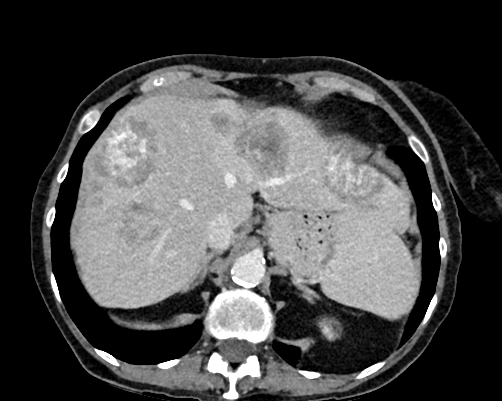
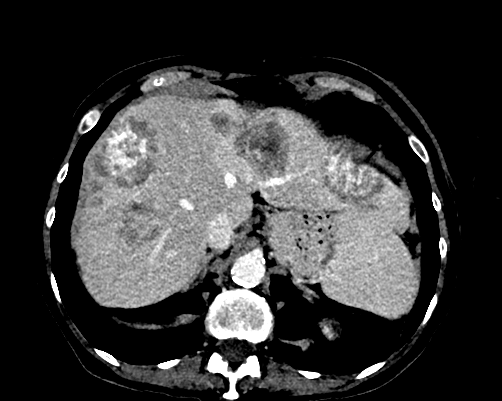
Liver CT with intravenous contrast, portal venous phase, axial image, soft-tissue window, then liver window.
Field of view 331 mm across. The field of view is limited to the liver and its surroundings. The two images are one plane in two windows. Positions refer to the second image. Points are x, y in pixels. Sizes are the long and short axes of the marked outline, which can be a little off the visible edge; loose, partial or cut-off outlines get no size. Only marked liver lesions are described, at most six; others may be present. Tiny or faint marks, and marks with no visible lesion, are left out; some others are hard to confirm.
This slice shows four marked areas, which belong to three liver lesions. (1a) 5.8 x 3.9 cm part with heterogeneous enhancement in the liver, at (125, 157). (2) Large hypoattenuating mass in the left liver lobe, at (261, 140). (3) Mass with heterogeneous contrast enhancement, in the left hepatic lobe, at (354, 175). (1b) 3.1 x 2.7 cm hypoattenuating part mainly in the right lobe, at (141, 220). Part 1a ranges from about 80 to 185 HU.